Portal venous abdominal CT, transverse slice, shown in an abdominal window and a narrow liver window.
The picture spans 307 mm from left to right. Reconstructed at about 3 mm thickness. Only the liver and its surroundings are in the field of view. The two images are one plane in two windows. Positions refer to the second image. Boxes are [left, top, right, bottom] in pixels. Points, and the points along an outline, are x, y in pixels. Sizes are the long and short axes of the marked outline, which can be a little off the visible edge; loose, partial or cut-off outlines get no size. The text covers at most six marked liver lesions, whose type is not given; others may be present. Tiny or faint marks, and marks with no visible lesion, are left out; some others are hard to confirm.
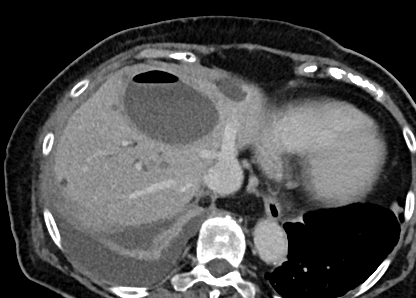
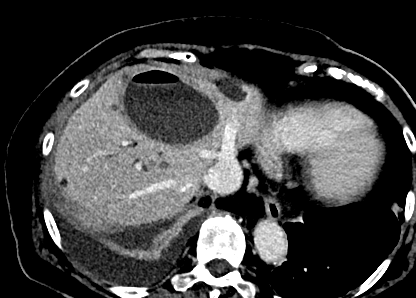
FINDINGS: This slice shows at least three marked liver lesions. (1) 71 by 50 mm ovoid hypoattenuating focal lesion in the liver, within [124, 71, 217, 145]. (2) Ovoid hypoattenuating lesion, 20 by 14 mm, in the left liver lobe, within [221, 79, 245, 101]. (3) Hypoattenuating lesion, 6 mm, in the right hepatic lobe, within [61, 179, 66, 186]. At this size, lesion 3 is too small to characterize. Lesion 1 is hypoattenuating to the liver parenchyma by about 65 HU (20 versus 85 HU). It is heterogeneous. It is well defined.
IMPRESSION: Multiple liver lesions in both lobes, up to 7.1 cm here. All are hypoattenuating to the liver.